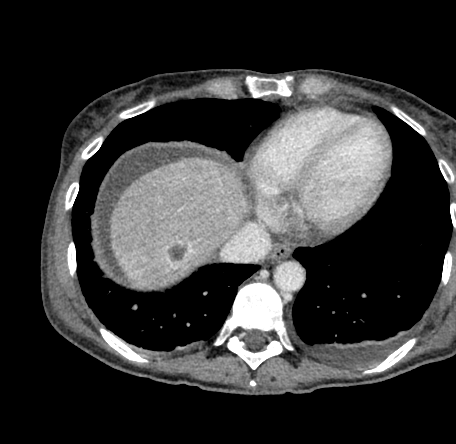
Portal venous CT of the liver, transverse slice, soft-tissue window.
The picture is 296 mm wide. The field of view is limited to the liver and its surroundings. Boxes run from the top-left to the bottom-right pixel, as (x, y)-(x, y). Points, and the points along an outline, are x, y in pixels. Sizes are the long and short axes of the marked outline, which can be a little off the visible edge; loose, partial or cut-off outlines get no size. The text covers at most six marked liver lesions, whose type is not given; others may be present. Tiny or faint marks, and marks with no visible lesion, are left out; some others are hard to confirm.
Hypoattenuating lesion in the right hepatic lobe, about 11 by 10 mm. It measures about 30 HU against about 120 HU in the liver around it. It is well circumscribed. Position: (169, 245)-(185, 259).